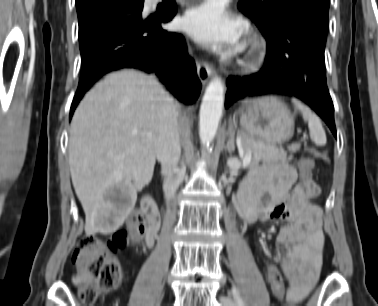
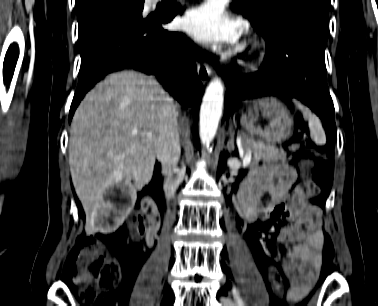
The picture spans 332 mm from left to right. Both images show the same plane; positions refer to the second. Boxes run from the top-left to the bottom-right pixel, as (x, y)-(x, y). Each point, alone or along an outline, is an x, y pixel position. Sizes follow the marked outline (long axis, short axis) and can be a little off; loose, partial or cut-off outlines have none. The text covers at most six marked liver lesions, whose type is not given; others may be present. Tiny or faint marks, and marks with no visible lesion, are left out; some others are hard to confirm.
Portal venous liver CT, coronal reconstruction, soft-tissue window, then liver window.
Findings: There is a hypoattenuating mass in the right liver lobe, measuring about 5.0 x 2.9 cm. Its attenuation is about 70 HU; the adjacent liver is about 110 HU. It enhances only in part, measuring from about 35 to 100 HU. Its edge follows (113, 185) (133, 187) (130, 207) (127, 210) (126, 216) (123, 216) (115, 227) (109, 227) (108, 229) (105, 227) (103, 229) (95, 229) (94, 219) (97, 213) (97, 205) (105, 204) (102, 195) (104, 187) (112, 187).
IMPRESSION: Hypoattenuating mass in the right liver lobe, 5.0 cm on this plane.